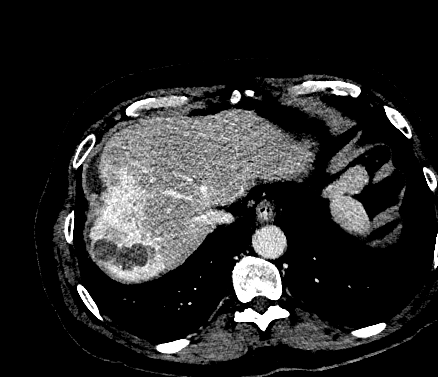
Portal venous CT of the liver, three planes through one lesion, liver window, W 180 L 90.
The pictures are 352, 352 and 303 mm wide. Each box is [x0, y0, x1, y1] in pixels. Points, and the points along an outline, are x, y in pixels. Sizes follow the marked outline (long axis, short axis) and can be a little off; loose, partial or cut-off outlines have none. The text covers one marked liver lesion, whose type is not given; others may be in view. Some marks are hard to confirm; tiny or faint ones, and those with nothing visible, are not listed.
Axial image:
This slice shows a lobulated hypoattenuating, poorly enhancing lesion in the right lobe, toward the back, about 50 x 25 mm overall. It is hypoattenuating to the liver parenchyma by about 75 HU (55 versus 130 HU). It could be a cluster of lesions or two adjacent lesions that have merged. Position: [92, 232, 153, 269].
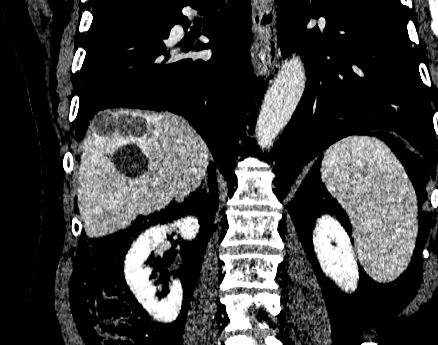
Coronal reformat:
50 x 21 mm. Its bounding box is [92, 111, 153, 136].
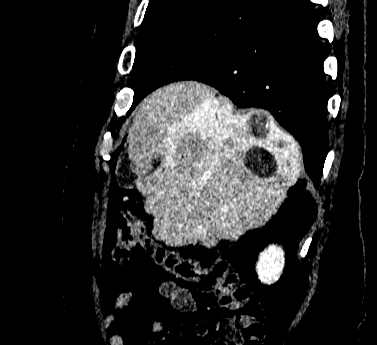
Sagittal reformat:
22 x 20 mm. It lies within [246, 112, 268, 137].
IMPRESSION: The lesion has a longest axial diameter of 50 mm over all slices, spans 23 mm from top to bottom and holds about 13 mL.